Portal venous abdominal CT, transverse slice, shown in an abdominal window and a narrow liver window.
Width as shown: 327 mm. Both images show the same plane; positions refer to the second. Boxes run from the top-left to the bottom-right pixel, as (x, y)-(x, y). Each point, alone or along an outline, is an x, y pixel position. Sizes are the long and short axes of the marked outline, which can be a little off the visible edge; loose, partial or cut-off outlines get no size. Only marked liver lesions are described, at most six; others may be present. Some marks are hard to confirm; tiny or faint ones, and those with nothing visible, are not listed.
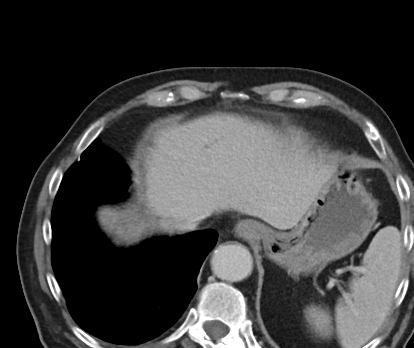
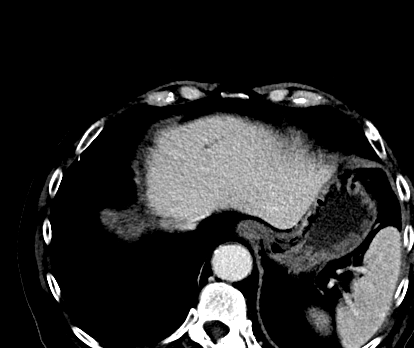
On this image: A hypoattenuating mass lesion is seen in the liver. It is hypoattenuating to the liver parenchyma by about 65 HU (40 versus 105 HU). It is partially enhancing, ranging from about -5 to 55 HU. It lies at (119, 223).
Summary: Hypoattenuating mass lesion in the liver on this slice.